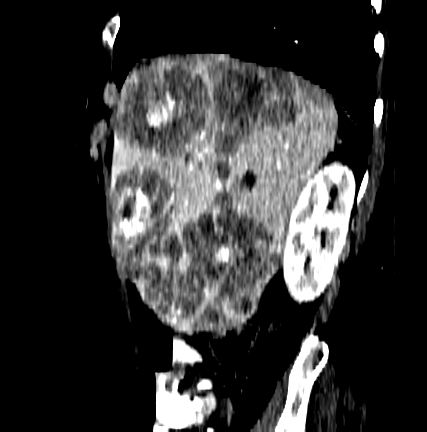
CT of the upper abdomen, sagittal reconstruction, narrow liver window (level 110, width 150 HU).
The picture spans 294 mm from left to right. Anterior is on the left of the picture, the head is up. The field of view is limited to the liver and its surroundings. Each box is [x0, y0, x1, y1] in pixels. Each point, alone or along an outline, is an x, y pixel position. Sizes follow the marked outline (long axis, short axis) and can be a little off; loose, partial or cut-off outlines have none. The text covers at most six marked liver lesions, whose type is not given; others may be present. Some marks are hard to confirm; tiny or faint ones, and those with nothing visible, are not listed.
One marked liver lesion appears as three separate parts on this plane. (1a) Large lobulated hypoattenuating part mostly in the right hepatic lobe, at (203, 280). (1b) Large hypoattenuating part in the liver, subcapsular, at (165, 109). (1c) Hypoattenuating part, in the right lobe, at (248, 181). Part 1a is hypoattenuating to the liver parenchyma by about 40 HU (95 versus 135 HU). Its attenuation is heterogeneous, from about 65 to 160 HU. It could be a cluster of lesions or two adjacent lesions that have merged.